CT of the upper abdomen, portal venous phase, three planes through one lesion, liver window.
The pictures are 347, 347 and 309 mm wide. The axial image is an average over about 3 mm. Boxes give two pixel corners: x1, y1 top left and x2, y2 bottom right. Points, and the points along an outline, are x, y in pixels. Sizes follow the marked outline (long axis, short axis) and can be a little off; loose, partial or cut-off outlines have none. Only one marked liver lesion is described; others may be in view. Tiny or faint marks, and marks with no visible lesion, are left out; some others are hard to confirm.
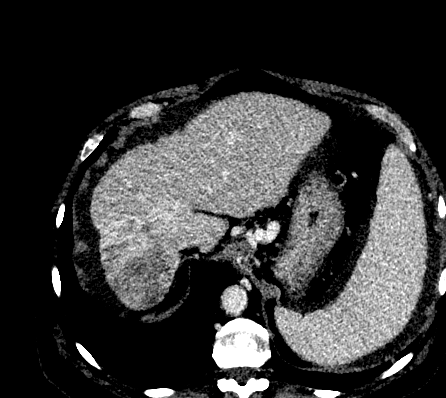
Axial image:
This slice shows a large hypoattenuating lesion mostly in the right hepatic lobe. It is hypoattenuating to the liver parenchyma by about 25 HU (90 versus 115 HU). Position: (141, 270).
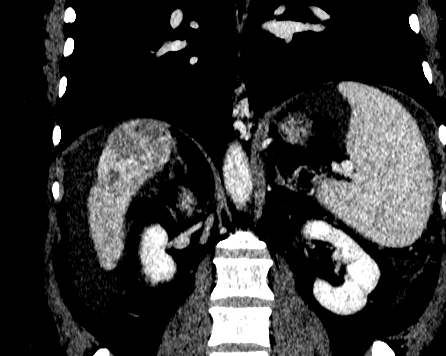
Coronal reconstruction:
Location on the image: (134, 149).
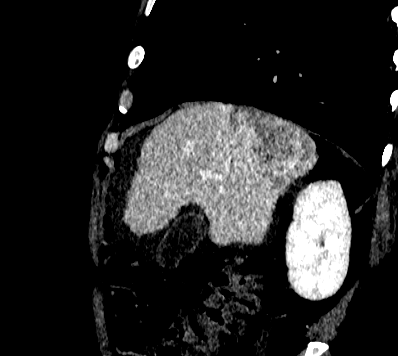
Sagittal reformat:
Location on the image: (276, 145).
Conclusion: Large hypoattenuating lesion mostly in the right hepatic lobe.